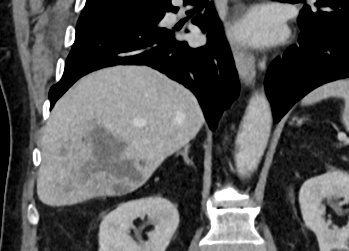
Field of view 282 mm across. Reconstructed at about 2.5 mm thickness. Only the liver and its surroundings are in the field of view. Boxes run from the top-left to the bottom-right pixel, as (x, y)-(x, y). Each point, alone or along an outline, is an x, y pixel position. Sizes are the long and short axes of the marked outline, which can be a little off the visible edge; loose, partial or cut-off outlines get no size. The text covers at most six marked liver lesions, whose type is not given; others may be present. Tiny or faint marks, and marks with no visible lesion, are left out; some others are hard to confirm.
Abdominal CT with intravenous contrast, portal venous phase, coronal reformatted image, soft-tissue window.
Large hypoattenuating lesion in the right hepatic lobe, subcapsular. Its attenuation is about 55 HU; the adjacent liver is about 95 HU. It enhances only in part, measuring from about 25 to 90 HU. It may consist of adjoining lesions. Position: (98, 164).